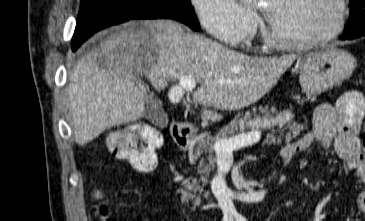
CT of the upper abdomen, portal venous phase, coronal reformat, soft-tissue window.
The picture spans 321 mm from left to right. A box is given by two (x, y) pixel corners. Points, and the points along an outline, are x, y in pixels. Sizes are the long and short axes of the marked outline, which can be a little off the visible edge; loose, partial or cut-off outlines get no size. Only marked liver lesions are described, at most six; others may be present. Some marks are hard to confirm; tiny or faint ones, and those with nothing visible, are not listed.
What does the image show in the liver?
Large poorly enhancing, hypoattenuating lesion in the right liver lobe, subcapsular.
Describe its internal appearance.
It measures about 50 HU against about 90 HU in the liver around it.
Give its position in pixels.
Location on the image: (136, 48).